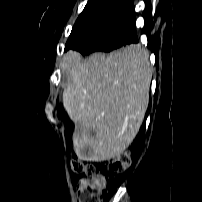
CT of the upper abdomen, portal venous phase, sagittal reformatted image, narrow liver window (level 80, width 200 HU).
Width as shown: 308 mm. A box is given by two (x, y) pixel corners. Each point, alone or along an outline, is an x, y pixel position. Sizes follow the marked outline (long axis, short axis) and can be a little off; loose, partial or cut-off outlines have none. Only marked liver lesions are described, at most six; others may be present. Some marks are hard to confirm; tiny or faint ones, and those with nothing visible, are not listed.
- Findings: This plane shows three marked areas, which belong to two liver lesions. (1a) Lobulated slightly hypoattenuating part, in the right hepatic lobe, at (91, 132). (1b) 23 by 17 mm ovoid hypoattenuating part in the right liver lobe, within (81, 143)-(93, 157). (2) Hypoattenuating lesion, 21 by 17 mm, in the right hepatic lobe, anteriorly, within (61, 71)-(72, 84).
- Appearance: Part 1a's attenuation is about 70 HU; the adjacent liver is about 85 HU. It could be a cluster of lesions or two adjacent lesions that have merged.
- Impression: Multiple liver lesions in the right lobe. All are hypoattenuating to the liver.